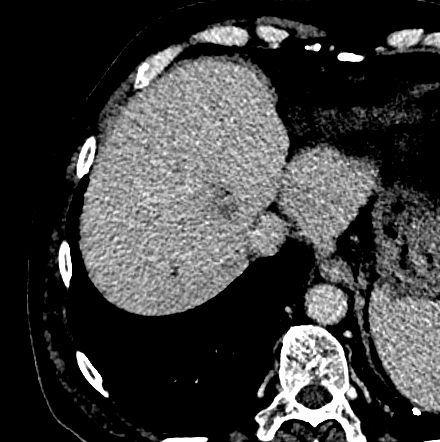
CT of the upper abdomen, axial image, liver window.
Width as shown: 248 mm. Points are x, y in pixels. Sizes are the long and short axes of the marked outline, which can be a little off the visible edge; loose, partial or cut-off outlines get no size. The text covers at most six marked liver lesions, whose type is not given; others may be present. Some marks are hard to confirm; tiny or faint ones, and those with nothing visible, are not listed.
Description: Two marked liver lesions are seen on this slice. (1) Hypoattenuating lesion, in the liver, at (222, 203). This slice passes near its upper end. (2) Hypoattenuating focal lesion, 4 mm, in the right liver lobe, at (174, 273). At this size, lesion 2 is too small to characterize. Lesion 1's attenuation is about 70 HU; the adjacent liver is about 95 HU.
Summary: Two liver lesions on this slice.